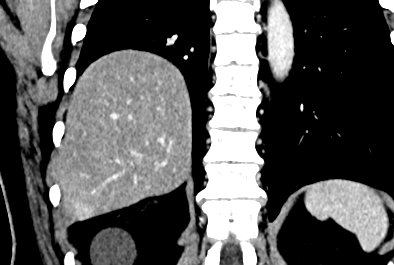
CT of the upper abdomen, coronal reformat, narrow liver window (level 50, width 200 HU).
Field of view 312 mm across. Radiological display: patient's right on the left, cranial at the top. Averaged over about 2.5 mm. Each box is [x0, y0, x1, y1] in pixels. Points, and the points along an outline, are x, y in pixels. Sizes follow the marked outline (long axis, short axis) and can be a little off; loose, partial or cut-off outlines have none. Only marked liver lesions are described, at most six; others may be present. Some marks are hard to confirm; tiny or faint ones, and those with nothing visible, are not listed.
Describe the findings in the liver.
A hyperattenuating lesion is seen in the right lobe.
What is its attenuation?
It is hyperattenuating to the liver parenchyma by about 30 HU (100 versus 70 HU).
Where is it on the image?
Position: (79, 210).